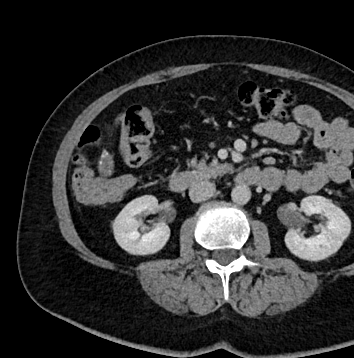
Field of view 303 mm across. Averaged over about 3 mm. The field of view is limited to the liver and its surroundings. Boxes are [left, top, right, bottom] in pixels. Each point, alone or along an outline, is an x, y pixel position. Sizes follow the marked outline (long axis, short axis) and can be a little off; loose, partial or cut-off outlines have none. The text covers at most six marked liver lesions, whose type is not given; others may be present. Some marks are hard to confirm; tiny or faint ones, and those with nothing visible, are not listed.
Liver CT with intravenous contrast, portal venous phase, axial image, soft-tissue window, W 360 L 60.
{"findings": "Lesion in the right hepatic lobe.", "position": "(105, 163).", "impression": "Lesion in the right hepatic lobe on this slice."}